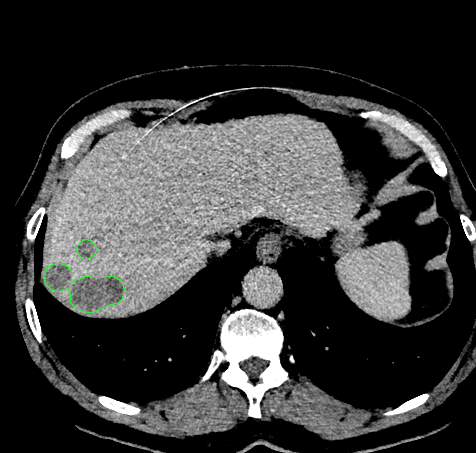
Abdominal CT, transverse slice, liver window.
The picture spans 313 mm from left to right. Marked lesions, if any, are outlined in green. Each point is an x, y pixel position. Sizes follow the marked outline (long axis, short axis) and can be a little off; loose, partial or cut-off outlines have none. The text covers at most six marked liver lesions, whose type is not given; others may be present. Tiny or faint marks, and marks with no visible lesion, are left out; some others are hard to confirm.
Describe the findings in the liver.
This slice shows two marked liver lesions. (1) Lobulated hypoattenuating lesion in the right hepatic lobe, toward the back, 5.3 x 2.3 cm overall, at (88, 294). (2) 1.2 x 1.2 cm rounded hypoattenuating lesion in the right lobe, at (86, 249).
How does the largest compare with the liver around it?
Lesion 1's attenuation is about 50 HU; the adjacent liver is about 85 HU. Its outline is notched, as when neighboring lesions touch.